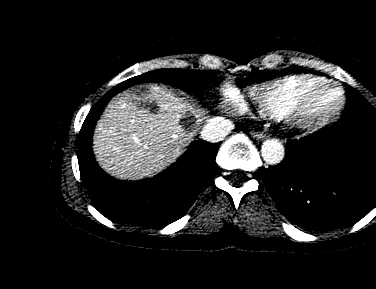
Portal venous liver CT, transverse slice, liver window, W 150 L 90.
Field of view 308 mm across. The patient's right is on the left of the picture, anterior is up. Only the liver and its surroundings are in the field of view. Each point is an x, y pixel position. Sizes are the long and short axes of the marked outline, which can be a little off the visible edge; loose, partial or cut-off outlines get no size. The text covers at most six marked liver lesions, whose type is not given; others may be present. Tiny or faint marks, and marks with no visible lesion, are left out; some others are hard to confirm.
FINDINGS: Two marked liver lesions are seen on this slice. (1) 17 by 16 mm rounded hypoattenuating, poorly enhancing focal lesion in the liver, at (189, 122). (2) Poorly enhancing, hypoattenuating lesion, in the right lobe, anteriorly, at (151, 106). Lesion 1's attenuation is about 55 HU; the adjacent liver is about 115 HU.
Summary: Multiple liver lesions.